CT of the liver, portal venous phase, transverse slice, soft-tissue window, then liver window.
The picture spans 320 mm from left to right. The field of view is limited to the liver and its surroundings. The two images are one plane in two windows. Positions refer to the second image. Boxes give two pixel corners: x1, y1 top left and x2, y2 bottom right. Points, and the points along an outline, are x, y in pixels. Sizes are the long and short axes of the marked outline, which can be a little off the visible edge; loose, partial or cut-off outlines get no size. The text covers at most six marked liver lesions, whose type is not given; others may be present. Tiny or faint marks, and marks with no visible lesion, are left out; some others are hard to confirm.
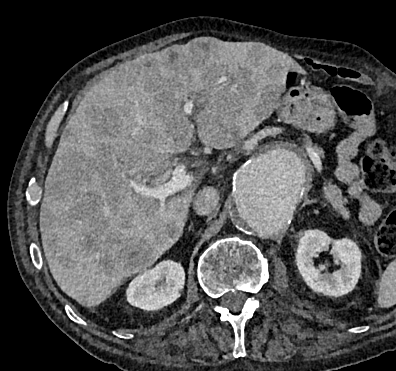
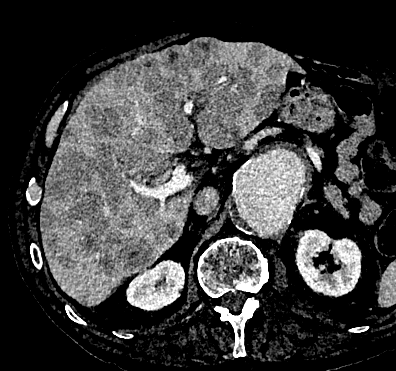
On this image: One marked liver lesion appears as nine separate parts on this slice. (1a) Large hypoattenuating part, mostly in the left hepatic lobe, at (227, 84). (1b) Large hypoattenuating part, in the right lobe, at (113, 248). (1c) Lobulated part with heterogeneous contrast enhancement, in the right liver lobe, at (164, 228). (1d) 34 x 27 mm hypoattenuating part in the right hepatic lobe, anteriorly, outline 88,106 94,106 99,108 113,107 120,112 122,124 118,134 114,137 101,137 94,134 91,131 86,120 85,110. (1e) Part with heterogeneous enhancement in the left lobe, at (222, 133). (1f) Ovoid hypoattenuating part, 16 x 9 mm, in the right lobe, outline 51,234 54,235 57,239 58,246 57,251 55,253 47,246 47,240. Part 1a is hypoattenuating to the liver parenchyma by about 20 HU (70 versus 90 HU). It may consist of adjoining lesions.